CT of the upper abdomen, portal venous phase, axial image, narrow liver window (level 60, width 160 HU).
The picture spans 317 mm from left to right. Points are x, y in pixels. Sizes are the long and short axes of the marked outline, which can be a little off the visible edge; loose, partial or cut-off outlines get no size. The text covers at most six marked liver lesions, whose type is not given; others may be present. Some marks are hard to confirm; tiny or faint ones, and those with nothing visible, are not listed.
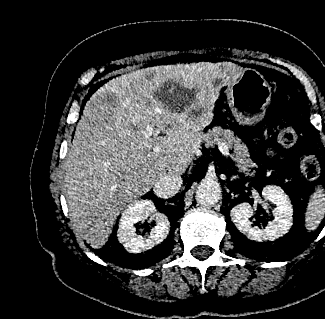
On this image: Four focal liver lesions are marked on this slice. (1) 5.4 x 3.9 cm poorly enhancing, hypoattenuating mass mainly in the left lobe, at (175, 97). (2) Faintly hypoattenuating lesion, mostly in the right hepatic lobe, subcapsular, at (100, 110). (3) 1.1 x 0.9 cm round hypoattenuating focal lesion in the left lobe, at (150, 74). (4) 0.9 cm hypoattenuating focal lesion in the left lobe, at (217, 82). Lesion 1 is hypoattenuating to the liver parenchyma by about 45 HU (35 versus 80 HU).
Impression: Four liver lesions in both lobes on this slice. All are hypoattenuating to the liver.